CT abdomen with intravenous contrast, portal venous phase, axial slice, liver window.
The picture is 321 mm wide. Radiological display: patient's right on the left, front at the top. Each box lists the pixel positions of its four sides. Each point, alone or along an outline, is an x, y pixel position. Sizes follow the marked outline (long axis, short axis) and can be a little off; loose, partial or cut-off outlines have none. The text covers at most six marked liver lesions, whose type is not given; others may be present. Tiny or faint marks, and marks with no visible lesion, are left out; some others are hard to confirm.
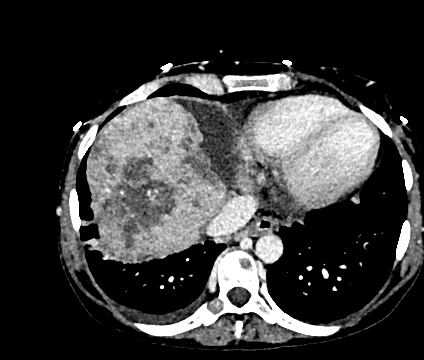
There are six marked areas on this slice; they are parts of four liver lesions. (1a) Large hypoattenuating part mainly in the right lobe, at (139, 200). (1b) Rounded hypoattenuating, poorly enhancing part, 10 x 9 mm, in the right lobe, outline (109, 160) (113, 162) (116, 166) (116, 170) (112, 173) (107, 172) (105, 169) (105, 165). (1c) Faintly hypoattenuating part in the liver, at (166, 144). (2) Hypoattenuating lesion in the liver, at (199, 199). (3) Hypoattenuating focal lesion, in the right hepatic lobe, at (97, 150). It is larger on the slices below. (4) Hypoattenuating lesion, in the liver, at (151, 125). Part 1a's attenuation is about 60 HU; the adjacent liver is about 100 HU. It is partially enhancing, ranging from about 35 to 95 HU. It may consist of adjoining lesions.